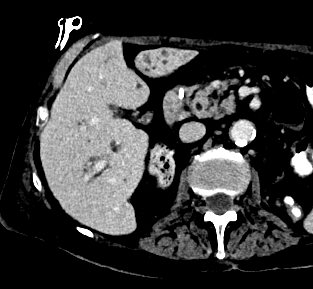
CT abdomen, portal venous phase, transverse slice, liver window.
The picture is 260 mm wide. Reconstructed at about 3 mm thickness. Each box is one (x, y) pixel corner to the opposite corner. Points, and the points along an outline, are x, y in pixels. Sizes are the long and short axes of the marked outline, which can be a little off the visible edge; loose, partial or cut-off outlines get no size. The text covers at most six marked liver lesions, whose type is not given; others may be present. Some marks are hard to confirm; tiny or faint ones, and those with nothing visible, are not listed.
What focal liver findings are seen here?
A hypoattenuating lesion is seen in the liver; it measures about 4 mm on this slice. It is too small to characterize.
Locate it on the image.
It lies within (137, 84) to (141, 87).